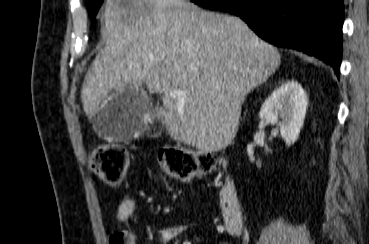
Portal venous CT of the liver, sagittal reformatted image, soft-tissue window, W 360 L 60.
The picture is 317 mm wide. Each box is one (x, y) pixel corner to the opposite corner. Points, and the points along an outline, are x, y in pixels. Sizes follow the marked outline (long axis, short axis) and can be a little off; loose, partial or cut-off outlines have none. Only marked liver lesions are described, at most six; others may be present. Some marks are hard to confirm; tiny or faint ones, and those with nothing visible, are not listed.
FINDINGS: There is a hypoattenuating, poorly enhancing lesion in the liver. It measures about 60 HU against about 95 HU in the liver around it. Location on the image: (139, 14).
IMPRESSION: Hypoattenuating, poorly enhancing lesion in the liver on this plane.